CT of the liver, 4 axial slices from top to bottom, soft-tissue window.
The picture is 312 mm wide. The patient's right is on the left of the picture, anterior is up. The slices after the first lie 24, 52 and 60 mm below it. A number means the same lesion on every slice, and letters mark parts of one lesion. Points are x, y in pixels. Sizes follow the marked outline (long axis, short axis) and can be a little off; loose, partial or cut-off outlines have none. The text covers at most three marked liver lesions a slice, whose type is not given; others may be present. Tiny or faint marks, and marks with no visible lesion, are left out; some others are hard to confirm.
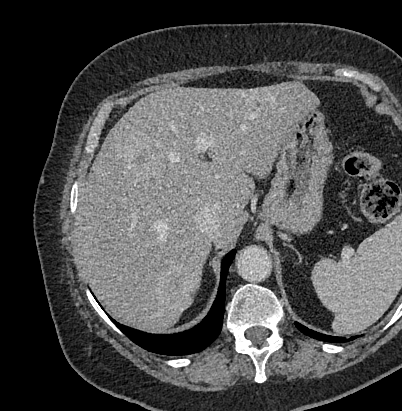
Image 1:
(1) Hypoattenuating lesion in the right lobe. This slice passes near its lower end. Position: (141, 159).
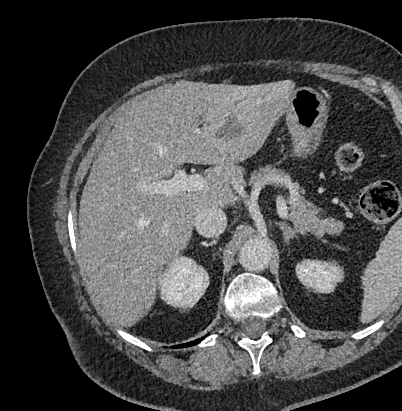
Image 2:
(2) This slice shows a hypoattenuating focal lesion in the left liver lobe, about 23 by 19 mm. It measures about 35 HU against about 80 HU in the liver around it.
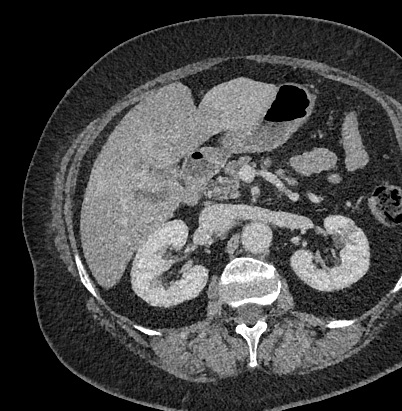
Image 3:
(3) Hypoattenuating lesion in the right hepatic lobe. It measures about 30 HU against about 75 HU in the liver around it. Location on the image: (159, 195).
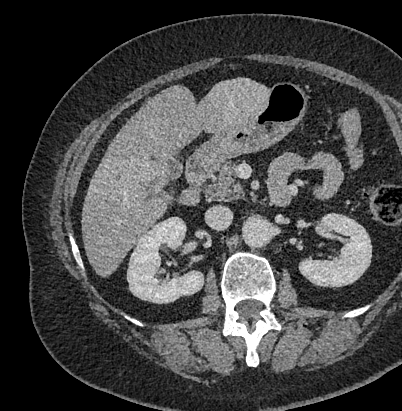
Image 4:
(3) This slice shows a hypoattenuating lesion in the right lobe. Its attenuation is about 35 HU; the adjacent liver is about 70 HU. It lies at (151, 194).
Conclusion: These slices show three marked liver lesions in both lobes. The largest by volume has a longest axial diameter of 24 mm over all slices, spans 21 mm from top to bottom and holds about 4.7 mL.